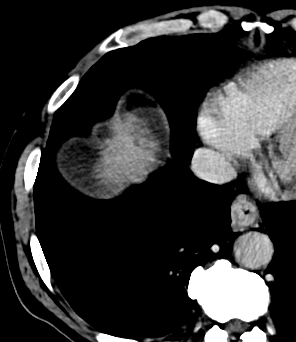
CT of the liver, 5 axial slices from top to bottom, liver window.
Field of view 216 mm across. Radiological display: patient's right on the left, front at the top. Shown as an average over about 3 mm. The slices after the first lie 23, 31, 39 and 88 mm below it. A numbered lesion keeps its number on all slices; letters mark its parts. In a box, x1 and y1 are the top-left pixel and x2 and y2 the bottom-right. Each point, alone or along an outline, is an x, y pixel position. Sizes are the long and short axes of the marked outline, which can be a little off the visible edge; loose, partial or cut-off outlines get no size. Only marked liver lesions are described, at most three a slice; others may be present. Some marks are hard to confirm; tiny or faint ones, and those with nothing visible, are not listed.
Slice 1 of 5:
(1) This slice shows a hypoattenuating lesion in the liver. Its attenuation is about 60 HU; the adjacent liver is about 80 HU. It lies at (144, 141).
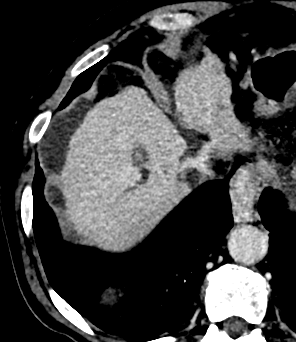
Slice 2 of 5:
(2) Hypoattenuating lesion in the liver, about 1.5 x 1.2 cm. It measures about 55 HU against about 100 HU in the liver around it. It lies within x1=131 y1=146 x2=147 y2=166.
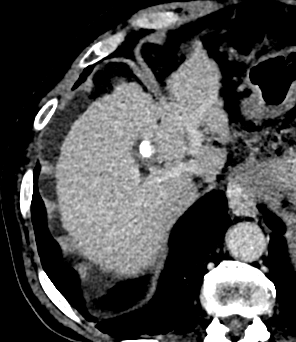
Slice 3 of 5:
(2) This slice shows a heterogeneous lesion in the liver, about 2.1 x 1.9 cm. A markedly hyperattenuating focus of over 300 HU lies within it at (144, 146). Its bounding box is x1=132 y1=139 x2=157 y2=167.
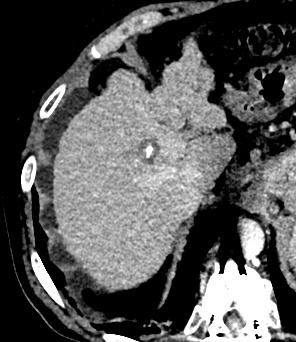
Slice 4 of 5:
(2) This slice shows a round slightly hypoattenuating lesion in the liver, about 1.6 x 1.5 cm. It measures about 90 HU against about 100 HU in the liver around it. It lies within x1=138 y1=140 x2=157 y2=159.
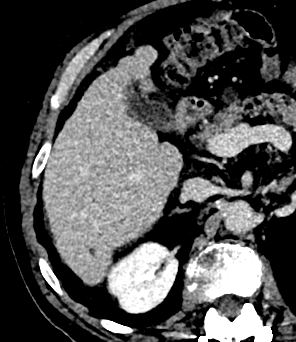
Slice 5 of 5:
(3) A hypoattenuating lesion is seen in the right lobe, posteriorly; it measures about 0.6 cm on this slice. It is too small to characterize. It lies within x1=88 y1=247 x2=95 y2=254.
Summary: These slices show three marked liver lesions. The largest by volume spans 20 mm transverse, 22 mm anteroposterior and 25 mm craniocaudal, volume about 4.8 mL.